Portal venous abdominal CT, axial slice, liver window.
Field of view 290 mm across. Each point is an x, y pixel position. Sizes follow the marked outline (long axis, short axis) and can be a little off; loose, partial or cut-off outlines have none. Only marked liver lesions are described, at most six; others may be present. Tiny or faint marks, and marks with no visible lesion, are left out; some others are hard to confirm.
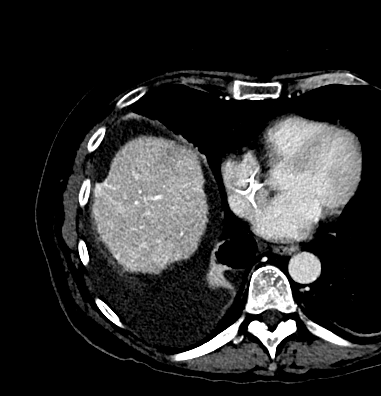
On this image: Mildly hypoattenuating lesion in the liver. It is larger on the slices below. It measures about 110 HU against about 125 HU in the liver around it. Position: (168, 156).
Impression: Mildly hypoattenuating lesion in the liver on this slice.